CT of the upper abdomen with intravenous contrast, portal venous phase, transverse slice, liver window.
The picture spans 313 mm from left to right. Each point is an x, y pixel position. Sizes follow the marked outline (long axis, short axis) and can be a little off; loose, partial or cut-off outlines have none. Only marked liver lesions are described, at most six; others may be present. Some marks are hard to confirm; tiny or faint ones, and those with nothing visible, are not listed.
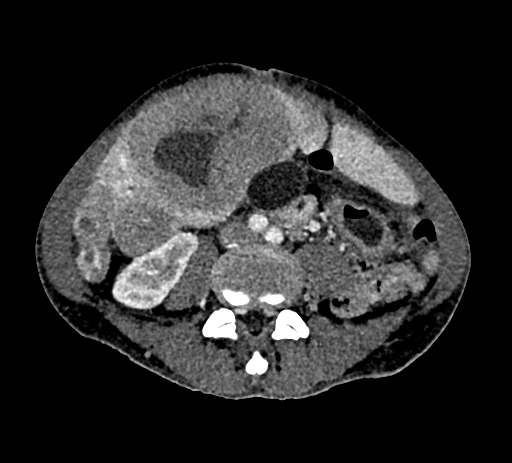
This slice shows two marked liver lesions. (1) Ovoid hypoattenuating lesion, 99 by 75 mm, in the liver, at (203, 145). (2) Faintly hypoattenuating mass lesion, in the right hepatic lobe, at (137, 227). Lesion 1 is hypoattenuating to the liver parenchyma by about 30 HU (75 versus 105 HU). It is partially enhancing, ranging from about 30 to 95 HU.